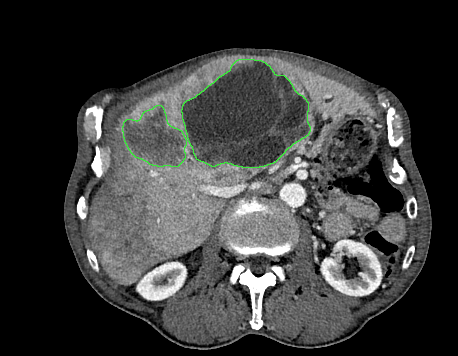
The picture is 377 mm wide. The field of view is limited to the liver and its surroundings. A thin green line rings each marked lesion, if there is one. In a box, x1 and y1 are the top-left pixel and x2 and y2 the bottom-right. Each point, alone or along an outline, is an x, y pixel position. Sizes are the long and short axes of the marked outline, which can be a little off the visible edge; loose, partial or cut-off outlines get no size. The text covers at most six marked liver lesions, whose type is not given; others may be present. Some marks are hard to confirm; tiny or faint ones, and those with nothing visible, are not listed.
Abdominal CT, portal venous phase, transverse slice, liver window, W 200 L 80.
- Findings: One marked liver lesion appears as two separate parts on this slice. (1a) 106 x 88 mm hypoattenuating part mainly in the left lobe, at (249, 117). (1b) 57 x 45 mm poorly enhancing, hypoattenuating part mostly in the right hepatic lobe, at (152, 139).
- Appearance: Part 1a measures about 30 HU against about 90 HU in the liver around it. Its margin is well defined.